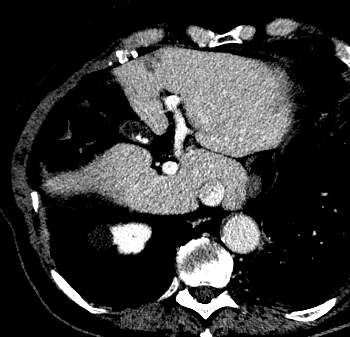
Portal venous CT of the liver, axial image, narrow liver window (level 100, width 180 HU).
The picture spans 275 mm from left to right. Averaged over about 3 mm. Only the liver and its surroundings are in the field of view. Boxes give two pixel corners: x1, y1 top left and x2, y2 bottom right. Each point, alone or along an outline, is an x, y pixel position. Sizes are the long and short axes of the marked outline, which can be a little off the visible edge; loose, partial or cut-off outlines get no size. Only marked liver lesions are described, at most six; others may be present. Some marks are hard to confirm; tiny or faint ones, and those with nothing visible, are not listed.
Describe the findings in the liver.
Hypoattenuating focal lesion in the liver, subcapsular, about 1.7 x 1.3 cm.
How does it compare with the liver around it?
Its attenuation is about 85 HU; the adjacent liver is about 120 HU.
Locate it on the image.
Its edge follows 153,52 156,52 158,54 159,61 152,72 145,69 142,62 142,58.